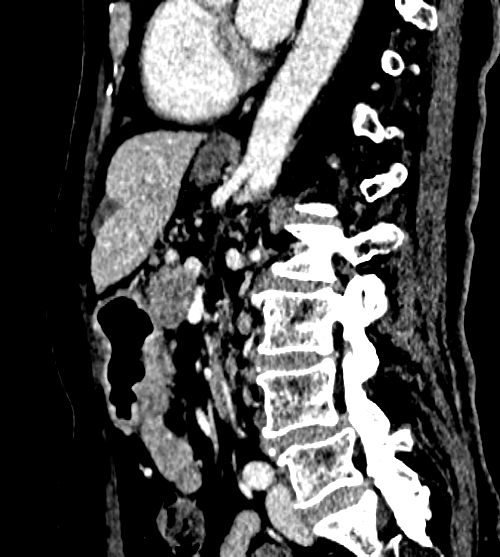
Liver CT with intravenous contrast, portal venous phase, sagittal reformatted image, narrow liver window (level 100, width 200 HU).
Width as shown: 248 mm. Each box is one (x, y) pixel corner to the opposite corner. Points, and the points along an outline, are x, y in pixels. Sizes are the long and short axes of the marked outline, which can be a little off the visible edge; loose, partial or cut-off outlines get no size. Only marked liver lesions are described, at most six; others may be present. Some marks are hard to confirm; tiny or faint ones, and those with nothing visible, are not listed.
This plane shows a hypoattenuating, poorly enhancing lesion in the left hepatic lobe, subcapsular, about 18 x 8 mm. Its attenuation is about 55 HU; the adjacent liver is about 135 HU. It is well defined. Outline: 107,200 116,200 118,209 111,212 110,219 103,220 102,227 94,229 93,218 96,210 99,209 99,206 103,206.